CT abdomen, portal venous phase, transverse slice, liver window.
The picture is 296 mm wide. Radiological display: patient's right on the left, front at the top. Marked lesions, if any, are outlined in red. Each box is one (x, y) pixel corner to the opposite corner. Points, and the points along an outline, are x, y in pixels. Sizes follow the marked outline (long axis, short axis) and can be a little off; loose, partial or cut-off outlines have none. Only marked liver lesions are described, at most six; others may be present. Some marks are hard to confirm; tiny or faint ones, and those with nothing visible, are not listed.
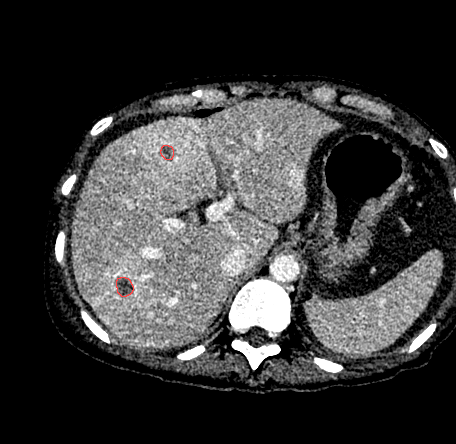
This slice shows two marked liver lesions. (1) Hypoattenuating lesion, 1.2 x 1.0 cm, in the right lobe, posteriorly, at (124, 286). (2) 0.9 x 0.7 cm hypoattenuating lesion in the liver, at (167, 152). Lesion 1 is hypoattenuating to the liver parenchyma by about 70 HU (60 versus 130 HU). Its margin is well defined.